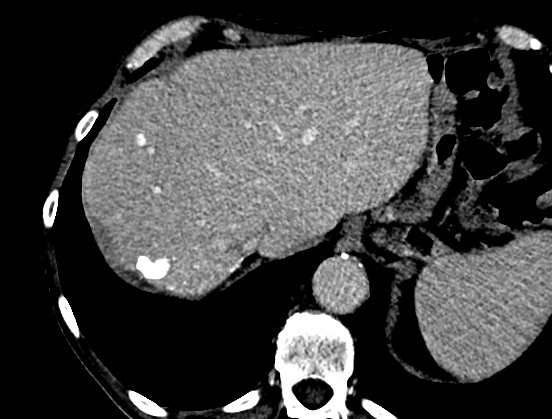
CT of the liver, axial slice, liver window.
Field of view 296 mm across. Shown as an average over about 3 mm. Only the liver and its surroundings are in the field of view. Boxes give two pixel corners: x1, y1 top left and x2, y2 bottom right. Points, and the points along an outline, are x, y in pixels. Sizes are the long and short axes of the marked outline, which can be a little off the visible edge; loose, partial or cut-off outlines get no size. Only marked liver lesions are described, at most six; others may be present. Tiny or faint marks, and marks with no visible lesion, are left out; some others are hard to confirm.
Findings: A markedly hyperattenuating lesion is seen in the right lobe; it measures about 1.7 x 1.3 cm on this slice. A markedly hyperattenuating focus of over 500 HU lies within it at (155, 272). It lies within x1=137 y1=255 x2=166 y2=278.
IMPRESSION: Markedly hyperattenuating lesion in the right lobe, 1.7 cm on this slice.